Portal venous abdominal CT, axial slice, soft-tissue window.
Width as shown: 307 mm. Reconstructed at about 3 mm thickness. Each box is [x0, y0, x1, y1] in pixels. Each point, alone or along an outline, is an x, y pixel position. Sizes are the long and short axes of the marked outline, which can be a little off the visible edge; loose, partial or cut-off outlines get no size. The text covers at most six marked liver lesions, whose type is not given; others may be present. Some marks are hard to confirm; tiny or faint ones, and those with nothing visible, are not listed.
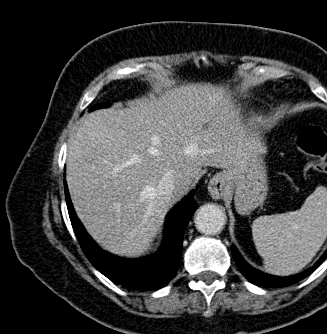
There is a hypoattenuating lesion in the left liver lobe, measuring about 6 mm. It is too small to characterize. Its bounding box is [203, 123, 207, 128].